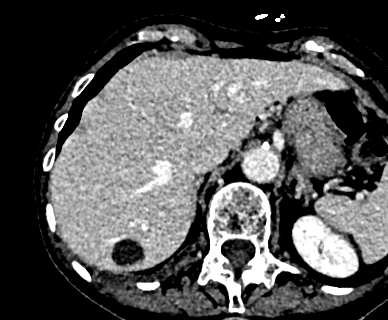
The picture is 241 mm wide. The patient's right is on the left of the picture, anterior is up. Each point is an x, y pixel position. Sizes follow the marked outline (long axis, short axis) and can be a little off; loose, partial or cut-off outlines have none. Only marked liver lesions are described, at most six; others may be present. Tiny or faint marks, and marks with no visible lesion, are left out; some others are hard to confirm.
Abdominal CT, portal venous phase, axial slice, liver window, W 160 L 80.
There is a round hypoattenuating lesion in the right liver lobe, toward the back, measuring about 19 by 16 mm. It measures about 10 HU against about 110 HU in the liver around it. It is well defined.